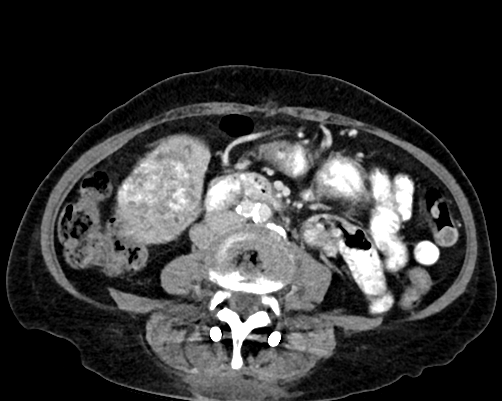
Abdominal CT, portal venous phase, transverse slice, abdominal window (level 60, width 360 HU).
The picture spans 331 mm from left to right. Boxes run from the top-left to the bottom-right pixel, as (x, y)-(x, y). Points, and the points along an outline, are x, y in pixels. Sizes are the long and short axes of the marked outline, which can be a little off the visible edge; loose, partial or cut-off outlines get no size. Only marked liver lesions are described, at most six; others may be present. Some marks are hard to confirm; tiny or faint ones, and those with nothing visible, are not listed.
Description: A mass lesion is seen mostly in the right hepatic lobe; it measures about 72 x 48 mm on this slice. It enhances unevenly, from about 85 to 185 HU. Position: (122, 138)-(204, 240).
IMPRESSION: Mass lesion mostly in the right hepatic lobe, 7.2 cm on this slice.